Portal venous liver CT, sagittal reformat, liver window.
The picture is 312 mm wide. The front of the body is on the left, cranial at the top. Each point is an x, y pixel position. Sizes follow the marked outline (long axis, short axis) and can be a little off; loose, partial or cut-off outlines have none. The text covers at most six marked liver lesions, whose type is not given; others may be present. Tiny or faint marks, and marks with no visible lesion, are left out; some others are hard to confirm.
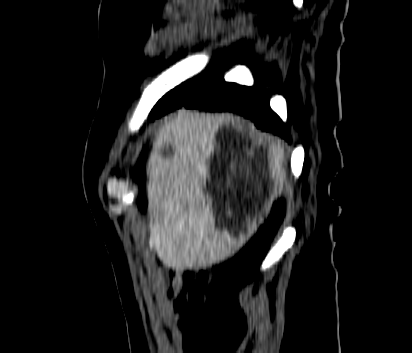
Findings: This plane shows two marked liver lesions. (1) 8.7 x 5.6 cm hypoattenuating mass lesion in the right hepatic lobe, at (241, 183). (2) 1.1 x 1.0 cm rounded poorly enhancing, hypoattenuating focal lesion in the right lobe, at (168, 150). Lesion 1's attenuation is about 30 HU; the adjacent liver is about 85 HU.
Impression: Multiple liver lesions in the right lobe, up to 8.7 cm here.